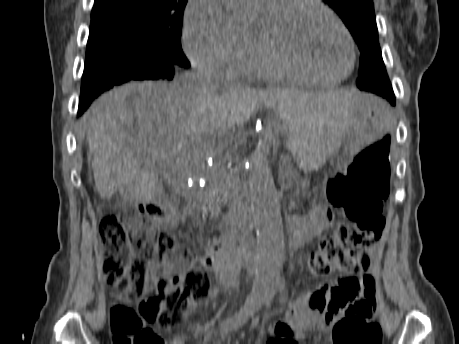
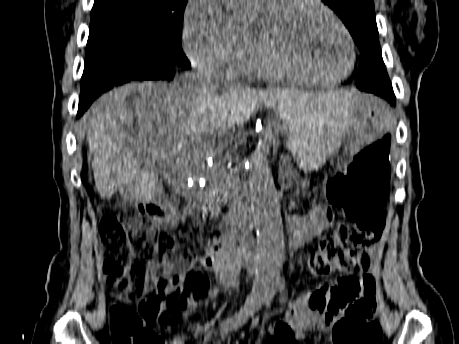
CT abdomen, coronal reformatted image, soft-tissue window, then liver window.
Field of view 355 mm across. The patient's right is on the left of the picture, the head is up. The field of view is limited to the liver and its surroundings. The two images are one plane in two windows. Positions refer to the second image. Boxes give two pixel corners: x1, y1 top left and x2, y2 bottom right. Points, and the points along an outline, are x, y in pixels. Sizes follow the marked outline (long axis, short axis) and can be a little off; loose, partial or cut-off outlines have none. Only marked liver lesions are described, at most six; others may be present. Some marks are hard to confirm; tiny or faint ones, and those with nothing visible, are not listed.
Findings: There is a large lesion in the right hepatic lobe. Location on the image: (149, 134).
IMPRESSION: Large lesion in the right hepatic lobe on this plane.